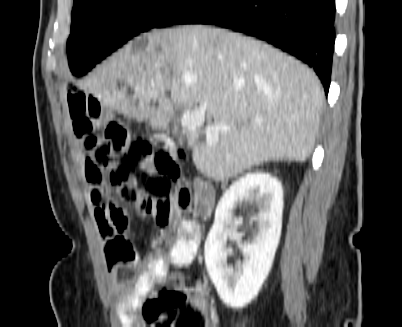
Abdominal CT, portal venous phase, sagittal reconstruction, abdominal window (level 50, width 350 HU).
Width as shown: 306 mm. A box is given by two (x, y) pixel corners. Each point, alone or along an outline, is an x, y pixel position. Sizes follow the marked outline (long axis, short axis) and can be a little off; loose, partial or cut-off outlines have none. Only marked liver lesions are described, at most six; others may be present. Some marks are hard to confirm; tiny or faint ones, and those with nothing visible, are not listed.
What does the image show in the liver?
A lesion is seen in the liver.
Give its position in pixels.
Location on the image: (146, 60).